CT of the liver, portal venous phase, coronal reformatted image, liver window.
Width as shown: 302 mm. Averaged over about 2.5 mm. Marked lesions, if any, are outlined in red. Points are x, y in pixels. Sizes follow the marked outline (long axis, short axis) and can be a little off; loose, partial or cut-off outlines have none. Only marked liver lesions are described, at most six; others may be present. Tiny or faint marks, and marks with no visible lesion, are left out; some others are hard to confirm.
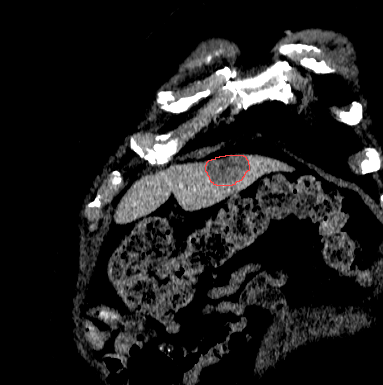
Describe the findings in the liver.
An oval hypoattenuating, poorly enhancing lesion is seen in the left lobe, subcapsular; it measures about 34 by 23 mm on this plane.
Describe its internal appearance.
Its attenuation is about 55 HU; the adjacent liver is about 95 HU.